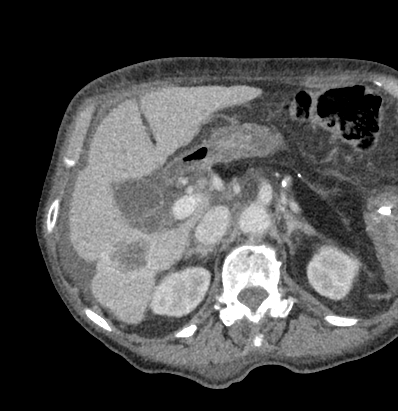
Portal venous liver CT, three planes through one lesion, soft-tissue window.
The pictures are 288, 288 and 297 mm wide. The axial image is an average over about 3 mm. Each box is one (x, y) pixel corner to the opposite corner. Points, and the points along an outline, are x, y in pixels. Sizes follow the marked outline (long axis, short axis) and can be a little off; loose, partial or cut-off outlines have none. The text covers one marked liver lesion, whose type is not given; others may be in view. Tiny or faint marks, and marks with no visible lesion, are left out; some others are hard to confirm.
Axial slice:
This slice shows a hypoattenuating, poorly enhancing lesion in the right lobe, about 28 x 23 mm. It measures about 50 HU against about 110 HU in the liver around it. Its bounding box is (111, 240) to (148, 271).
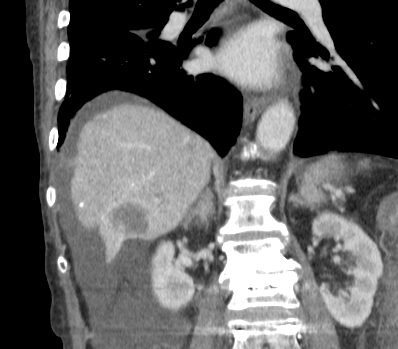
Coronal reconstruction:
29 x 23 mm. Its bounding box is (111, 202) to (147, 234).
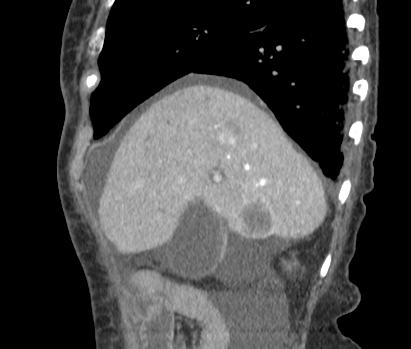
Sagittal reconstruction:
25 x 22 mm. It lies within (241, 202) to (271, 234).
IMPRESSION: The lesion is 2.7 x 2.3 x 2.5 cm in extent (transverse x anteroposterior x craniocaudal), about 8.1 mL.